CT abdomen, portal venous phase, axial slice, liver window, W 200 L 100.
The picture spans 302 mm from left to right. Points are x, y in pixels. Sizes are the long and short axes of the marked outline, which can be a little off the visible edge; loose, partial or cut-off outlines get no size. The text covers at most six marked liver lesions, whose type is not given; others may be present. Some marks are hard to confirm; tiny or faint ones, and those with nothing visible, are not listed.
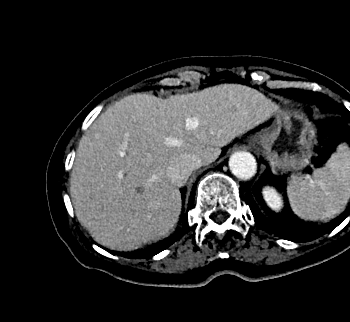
Findings: There is a hypoattenuating lesion in the right lobe, measuring about 7 mm. Position: (139, 190).
Summary: Hypoattenuating lesion, 7 mm, in the right lobe.